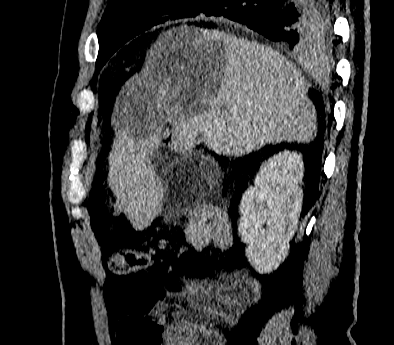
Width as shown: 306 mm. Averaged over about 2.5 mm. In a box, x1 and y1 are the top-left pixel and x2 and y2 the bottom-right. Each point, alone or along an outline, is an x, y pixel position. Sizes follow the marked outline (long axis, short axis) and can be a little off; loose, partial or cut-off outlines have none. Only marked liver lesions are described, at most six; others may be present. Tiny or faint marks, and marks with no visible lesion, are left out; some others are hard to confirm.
CT abdomen, sagittal reformat, narrow liver window (level 60, width 160 HU).
{"findings": "This plane shows at least two marked liver lesions. (1) Hypoattenuating mass, 106 x 65 mm, in the right lobe, subcapsular, outline 178,27 196,28 209,39 223,42 226,50 227,62 220,88 206,111 172,120 159,134 154,135 153,137 147,139 133,138 125,130 119,129 115,124 114,114 119,95 128,82 145,70 149,61 149,54 162,36. (2) Hypoattenuating lesion, in the right lobe, at (199, 136).", "appearance": "Lesion 1 measures about 40 HU against about 70 HU in the liver around it.", "impression": "Multiple liver lesions in the right lobe, up to 10.6 cm here."}